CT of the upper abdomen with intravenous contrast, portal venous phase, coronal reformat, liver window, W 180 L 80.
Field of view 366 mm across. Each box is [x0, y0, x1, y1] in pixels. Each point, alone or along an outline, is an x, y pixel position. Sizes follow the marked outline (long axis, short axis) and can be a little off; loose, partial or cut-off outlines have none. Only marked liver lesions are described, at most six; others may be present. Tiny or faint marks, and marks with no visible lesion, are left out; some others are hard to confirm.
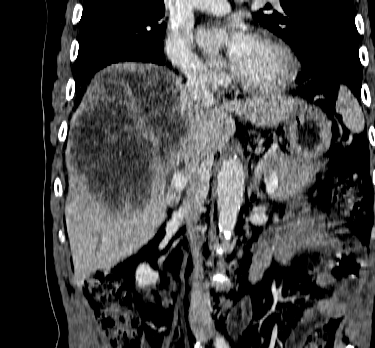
On this image: A large hypoattenuating, poorly enhancing mass is seen in the right hepatic lobe. Its attenuation is about 40 HU; the adjacent liver is about 90 HU. It lies at (135, 123).
Summary: Large hypoattenuating, poorly enhancing mass in the right hepatic lobe.